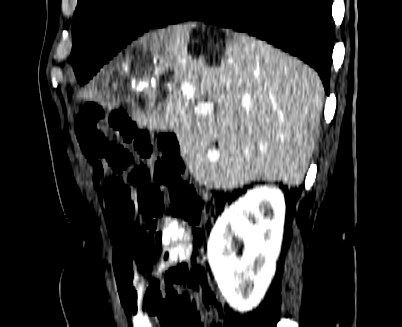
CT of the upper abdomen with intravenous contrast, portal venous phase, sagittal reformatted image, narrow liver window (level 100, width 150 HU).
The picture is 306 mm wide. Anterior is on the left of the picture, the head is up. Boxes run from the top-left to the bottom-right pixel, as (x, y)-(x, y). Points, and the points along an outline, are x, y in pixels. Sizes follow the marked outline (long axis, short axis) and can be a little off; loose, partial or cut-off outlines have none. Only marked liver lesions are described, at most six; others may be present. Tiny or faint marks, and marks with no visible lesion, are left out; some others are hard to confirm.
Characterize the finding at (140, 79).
Hypoattenuating mass mainly in the right lobe, subcapsular. It is hypoattenuating to the liver parenchyma by about 35 HU (80 versus 115 HU). It shows heterogeneous contrast enhancement, from about 50 to 145 HU.
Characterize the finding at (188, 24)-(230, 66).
Rounded hypoattenuating, poorly enhancing mass lesion in the right liver lobe, subcapsular, about 3.6 x 3.5 cm. It measures about 45 HU against about 125 HU in the liver around it. It is well circumscribed.